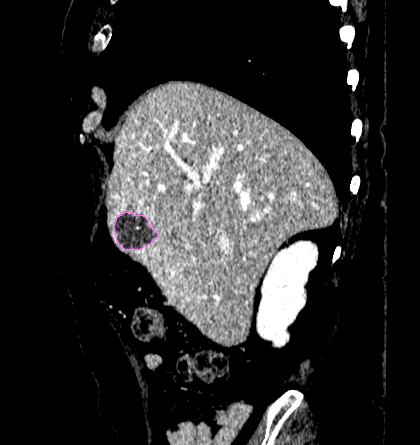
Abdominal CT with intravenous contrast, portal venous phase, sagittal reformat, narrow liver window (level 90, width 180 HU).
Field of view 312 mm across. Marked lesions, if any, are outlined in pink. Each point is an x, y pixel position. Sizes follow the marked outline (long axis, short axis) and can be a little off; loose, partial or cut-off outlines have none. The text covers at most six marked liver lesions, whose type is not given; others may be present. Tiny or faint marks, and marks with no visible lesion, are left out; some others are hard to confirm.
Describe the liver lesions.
This plane shows a round poorly enhancing, hypoattenuating lesion in the right lobe, anteriorly, about 3.2 x 2.7 cm.
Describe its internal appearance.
It is hypoattenuating to the liver parenchyma by about 75 HU (45 versus 120 HU). It is well defined.